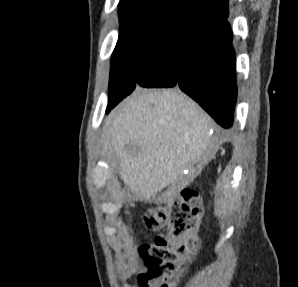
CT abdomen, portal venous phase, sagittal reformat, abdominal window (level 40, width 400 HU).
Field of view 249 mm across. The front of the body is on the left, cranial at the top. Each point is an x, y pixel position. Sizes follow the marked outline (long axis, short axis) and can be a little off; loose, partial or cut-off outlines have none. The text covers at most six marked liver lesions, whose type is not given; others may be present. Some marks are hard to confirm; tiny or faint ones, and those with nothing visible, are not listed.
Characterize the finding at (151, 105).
Hypoattenuating focal lesion in the right hepatic lobe, about 4 mm. It is too small to characterize.
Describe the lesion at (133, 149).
Poorly enhancing, hypoattenuating lesion in the right liver lobe, about 16 x 13 mm. It measures about 60 HU against about 95 HU in the liver around it.